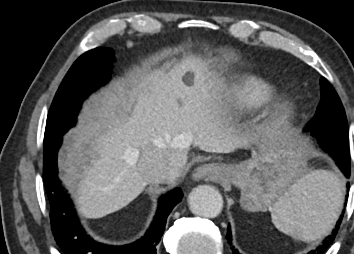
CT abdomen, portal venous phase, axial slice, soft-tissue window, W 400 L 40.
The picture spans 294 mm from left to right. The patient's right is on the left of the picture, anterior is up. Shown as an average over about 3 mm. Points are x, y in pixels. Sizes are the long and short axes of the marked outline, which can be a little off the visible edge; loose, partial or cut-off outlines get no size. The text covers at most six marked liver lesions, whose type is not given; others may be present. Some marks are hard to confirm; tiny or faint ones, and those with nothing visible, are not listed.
{"findings": "Rounded hypoattenuating lesion in the left liver lobe, about 1.2 x 1.1 cm.", "appearance": "It measures about 0 HU against about 100 HU in the liver around it. Its margin is well defined.", "position": "It lies at (188, 79).", "impression": "Rounded hypoattenuating lesion, 1.2 cm, in the left liver lobe."}